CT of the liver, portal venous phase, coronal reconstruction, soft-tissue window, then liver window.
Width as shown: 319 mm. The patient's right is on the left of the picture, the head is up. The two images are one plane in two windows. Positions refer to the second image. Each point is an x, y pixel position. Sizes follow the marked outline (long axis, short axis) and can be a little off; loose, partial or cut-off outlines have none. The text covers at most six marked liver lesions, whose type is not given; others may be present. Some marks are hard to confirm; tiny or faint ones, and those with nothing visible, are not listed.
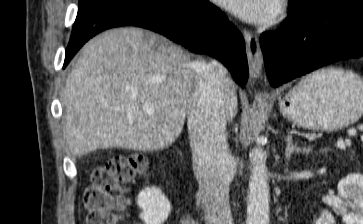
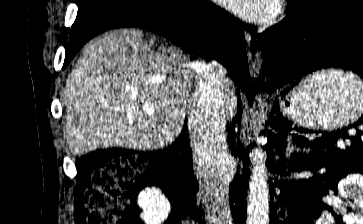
Two focal liver lesions are marked on this plane. (1) Hypoattenuating lesion in the right lobe, abutting the liver capsule, at (160, 44). (2) Hypoattenuating focal lesion in the right lobe, at (76, 120). Lesion 1 is hypoattenuating to the liver parenchyma by about 45 HU (30 versus 75 HU).